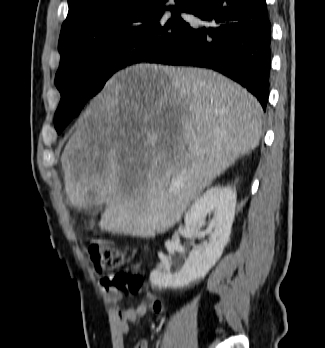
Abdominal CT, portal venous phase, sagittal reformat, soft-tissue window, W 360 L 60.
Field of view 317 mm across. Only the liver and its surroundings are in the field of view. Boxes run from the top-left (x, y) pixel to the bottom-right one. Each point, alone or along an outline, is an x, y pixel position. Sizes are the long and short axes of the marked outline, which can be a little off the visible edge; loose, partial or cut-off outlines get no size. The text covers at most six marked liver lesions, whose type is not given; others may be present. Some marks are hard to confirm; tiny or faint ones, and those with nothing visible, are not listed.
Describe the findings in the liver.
There is a large lobulated poorly enhancing, hypoattenuating lesion mostly in the right hepatic lobe, subcapsular.
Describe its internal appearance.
It measures about 40 HU against about 85 HU in the liver around it. It could be a cluster of lesions or two adjacent lesions that have merged.
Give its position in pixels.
Location on the image: (140, 124).